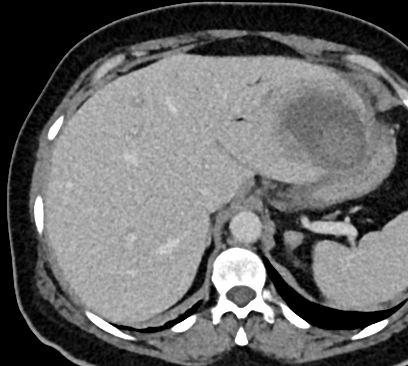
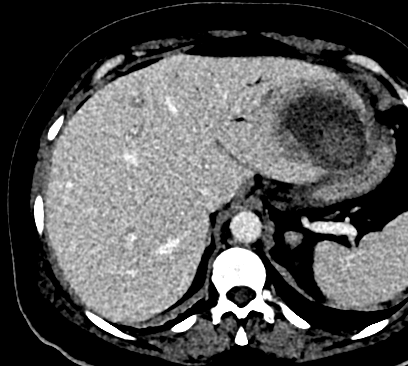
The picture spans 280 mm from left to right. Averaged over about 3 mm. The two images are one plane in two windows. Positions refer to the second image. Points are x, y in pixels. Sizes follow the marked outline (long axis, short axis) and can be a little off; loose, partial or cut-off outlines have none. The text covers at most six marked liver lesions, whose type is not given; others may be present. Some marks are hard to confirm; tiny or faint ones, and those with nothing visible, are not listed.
CT abdomen with intravenous contrast, portal venous phase, axial image, shown in an abdominal window and a narrow liver window.
Large hypoattenuating mass in the left hepatic lobe. Its attenuation is about 45 HU; the adjacent liver is about 100 HU. It enhances only in part, measuring from about 25 to 80 HU. Position: (316, 115).